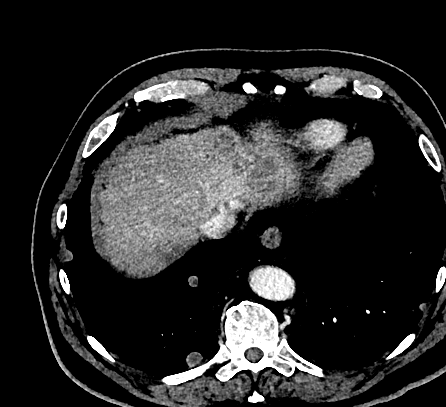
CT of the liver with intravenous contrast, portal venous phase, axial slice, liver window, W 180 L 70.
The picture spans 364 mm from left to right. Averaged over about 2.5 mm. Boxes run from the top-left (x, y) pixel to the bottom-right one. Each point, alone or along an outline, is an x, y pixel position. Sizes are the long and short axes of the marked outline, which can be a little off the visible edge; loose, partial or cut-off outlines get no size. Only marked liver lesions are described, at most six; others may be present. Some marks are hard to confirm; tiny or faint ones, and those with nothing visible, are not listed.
FINDINGS: This slice shows a mass lesion with heterogeneous contrast enhancement in the left hepatic lobe. It lies at (224, 146).
Summary: Mass lesion with heterogeneous contrast enhancement in the left hepatic lobe.